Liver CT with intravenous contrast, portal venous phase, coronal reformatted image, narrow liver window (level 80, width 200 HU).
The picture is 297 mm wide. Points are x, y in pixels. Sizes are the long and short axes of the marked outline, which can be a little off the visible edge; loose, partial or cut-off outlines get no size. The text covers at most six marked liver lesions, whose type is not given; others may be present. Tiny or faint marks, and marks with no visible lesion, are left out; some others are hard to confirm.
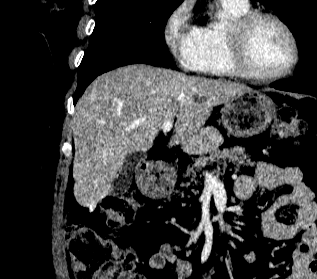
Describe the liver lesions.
This plane shows a poorly enhancing, hypoattenuating lesion in the left hepatic lobe, about 12 by 8 mm.
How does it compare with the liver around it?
It measures about 50 HU against about 95 HU in the liver around it.
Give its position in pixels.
It lies at (197, 98).